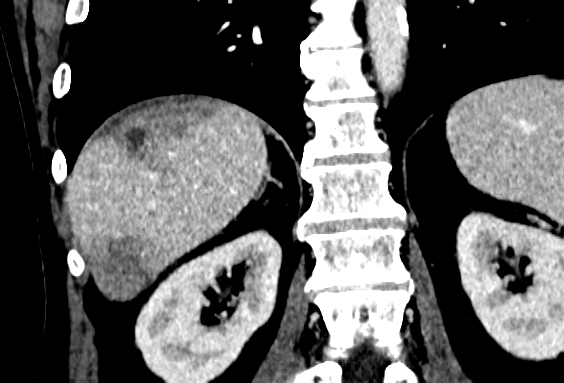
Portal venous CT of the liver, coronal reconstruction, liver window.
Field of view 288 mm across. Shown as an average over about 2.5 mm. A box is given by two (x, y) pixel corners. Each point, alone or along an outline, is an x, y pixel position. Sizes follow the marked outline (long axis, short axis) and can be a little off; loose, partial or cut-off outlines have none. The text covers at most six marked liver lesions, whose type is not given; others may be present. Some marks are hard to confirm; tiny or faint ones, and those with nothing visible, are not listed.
On this image: Two focal liver lesions are marked on this plane. (1) Hypoattenuating mass in the right hepatic lobe, at (122, 266). This plane passes near its edge. (2) Hypoattenuating lesion in the right liver lobe, subcapsular, at (170, 115). Lesion 1 measures about 70 HU against about 105 HU in the liver around it.
Impression: Two liver lesions in the right lobe on this plane.